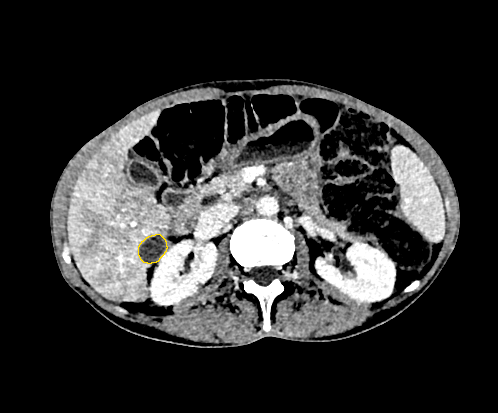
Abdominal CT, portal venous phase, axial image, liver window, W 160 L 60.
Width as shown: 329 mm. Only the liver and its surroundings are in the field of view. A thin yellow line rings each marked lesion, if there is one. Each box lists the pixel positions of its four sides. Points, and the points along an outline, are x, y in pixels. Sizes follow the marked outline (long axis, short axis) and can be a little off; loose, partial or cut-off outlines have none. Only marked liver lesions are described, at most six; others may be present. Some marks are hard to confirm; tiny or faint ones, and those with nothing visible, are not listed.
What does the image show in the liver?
Hypoattenuating lesion in the right liver lobe, about 2.0 x 1.6 cm.
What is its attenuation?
Its attenuation is about 25 HU; the adjacent liver is about 100 HU. Its margin is well defined.